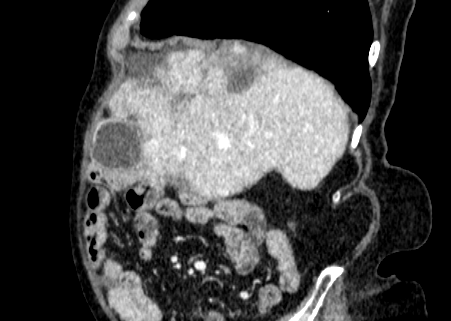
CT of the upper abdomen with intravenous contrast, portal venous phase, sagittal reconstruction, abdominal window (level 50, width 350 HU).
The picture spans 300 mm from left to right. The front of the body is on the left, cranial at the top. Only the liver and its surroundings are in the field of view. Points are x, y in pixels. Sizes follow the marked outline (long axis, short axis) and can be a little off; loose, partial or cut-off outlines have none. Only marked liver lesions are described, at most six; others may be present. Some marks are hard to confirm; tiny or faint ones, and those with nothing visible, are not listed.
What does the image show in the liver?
Rounded hypoattenuating lesion in the right liver lobe, abutting the liver capsule, about 3.6 x 3.2 cm.
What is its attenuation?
It measures about 75 HU against about 145 HU in the liver around it. It enhances only in part, measuring from about 25 to 115 HU.